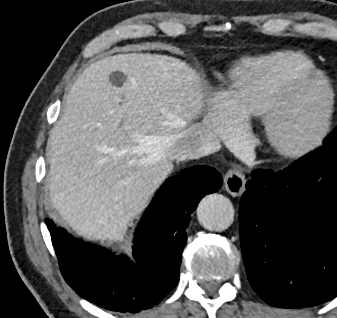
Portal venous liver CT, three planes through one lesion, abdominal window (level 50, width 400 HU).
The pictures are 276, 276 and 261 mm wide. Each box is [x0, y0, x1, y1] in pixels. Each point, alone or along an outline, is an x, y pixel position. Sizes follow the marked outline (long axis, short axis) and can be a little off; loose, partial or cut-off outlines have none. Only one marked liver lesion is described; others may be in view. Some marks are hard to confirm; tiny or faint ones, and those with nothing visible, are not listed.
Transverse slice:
This slice shows a hypoattenuating lesion in the liver, about 15 x 12 mm. Its attenuation is about 10 HU; the adjacent liver is about 120 HU. Its margin is well defined. Position: [109, 71, 126, 85].
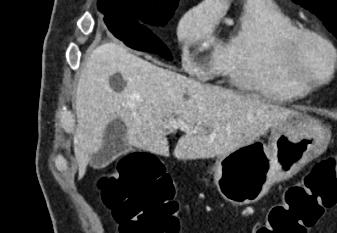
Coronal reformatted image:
16 x 14 mm. Location on the image: [109, 73, 126, 92].
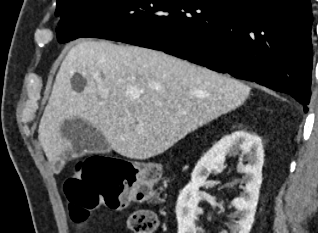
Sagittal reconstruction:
17 x 12 mm. Location on the image: [71, 73, 85, 92].
IMPRESSION: The lesion has a longest axial diameter of 15 mm over all slices, spans 16 mm from top to bottom and holds about 1.4 mL.